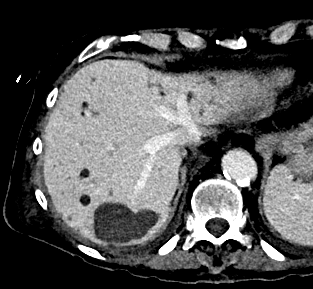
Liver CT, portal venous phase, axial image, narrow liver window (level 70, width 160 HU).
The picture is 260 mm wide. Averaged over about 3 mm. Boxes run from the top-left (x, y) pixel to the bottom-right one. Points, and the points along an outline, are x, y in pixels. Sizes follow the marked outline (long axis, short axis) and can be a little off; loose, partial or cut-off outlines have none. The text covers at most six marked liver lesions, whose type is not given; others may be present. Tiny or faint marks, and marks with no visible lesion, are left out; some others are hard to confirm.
FINDINGS: This slice shows at least four marked liver lesions. (1) Hypoattenuating mass, 55 by 34 mm, in the right lobe, posteriorly, outline 105,203 122,204 134,213 142,210 149,210 157,214 158,218 156,222 147,231 146,234 140,238 134,238 126,242 107,242 96,236 94,228 95,212 100,205. (2) Hypoattenuating lesion, 9 mm, in the right hepatic lobe, posteriorly, outline 83,195 89,197 89,202 85,205 82,204 80,201 80,198. (3) 9 by 7 mm hypoattenuating lesion in the right hepatic lobe, outline 83,169 88,170 88,175 86,177 80,176 80,173. (4) 3 mm hypoattenuating lesion in the right hepatic lobe, toward the back, outline 110,191 111,191 110,194 109,193. At this size, lesions 3 and 4 are too small to characterize. Lesion 1's attenuation is about 25 HU; the adjacent liver is about 100 HU. It is well circumscribed.
IMPRESSION: Multiple liver lesions in the right lobe, up to 5.5 cm here. All are hypoattenuating to the liver.